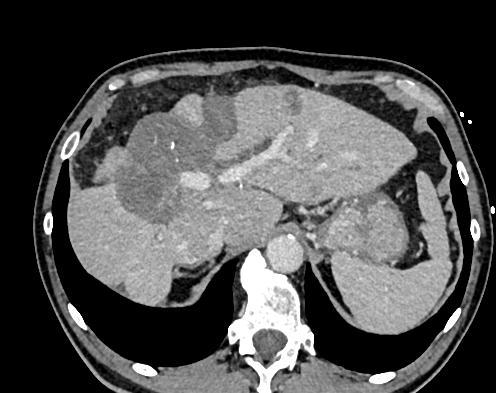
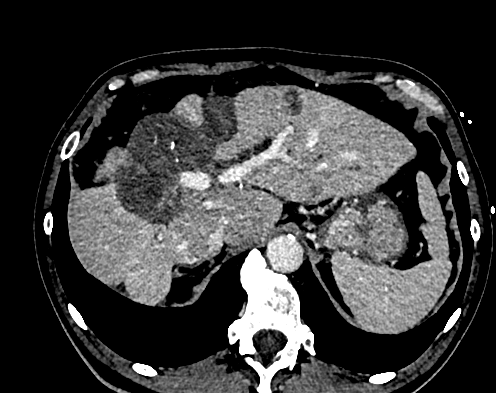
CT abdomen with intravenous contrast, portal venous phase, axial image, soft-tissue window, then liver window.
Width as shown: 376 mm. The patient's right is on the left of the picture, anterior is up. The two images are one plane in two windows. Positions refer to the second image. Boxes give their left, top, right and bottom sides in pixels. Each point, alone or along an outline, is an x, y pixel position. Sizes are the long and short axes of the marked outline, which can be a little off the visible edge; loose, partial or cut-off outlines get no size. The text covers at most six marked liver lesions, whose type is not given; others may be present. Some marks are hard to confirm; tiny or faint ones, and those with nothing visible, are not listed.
On this image: This slice shows at least three marked liver lesions. (1) Poorly enhancing, hypoattenuating mass, 114 by 61 mm overall, in the liver, outline (218, 97) (225, 97) (230, 104) (234, 119) (232, 133) (222, 139) (207, 139) (203, 145) (202, 161) (178, 173) (177, 186) (183, 210) (166, 224) (155, 224) (126, 209) (118, 198) (114, 178) (137, 127) (151, 117) (176, 116) (192, 128) (200, 128) (204, 122) (204, 104). (2) Oval poorly enhancing, hypoattenuating lesion, 20 by 13 mm, in the left liver lobe, outline (289, 89) (296, 90) (301, 101) (300, 111) (295, 114) (287, 112) (285, 108) (285, 101) (283, 96) (285, 92). (3) Hypoattenuating lesion in the left lobe, at (314, 192). It is larger on the slices above. Lesion 1 is hypoattenuating to the liver parenchyma by about 55 HU (45 versus 100 HU). It may consist of adjoining lesions.
Conclusion: Multiple liver lesions in both lobes, up to 11.4 cm here. All are hypoattenuating to the liver.